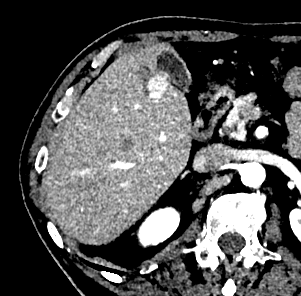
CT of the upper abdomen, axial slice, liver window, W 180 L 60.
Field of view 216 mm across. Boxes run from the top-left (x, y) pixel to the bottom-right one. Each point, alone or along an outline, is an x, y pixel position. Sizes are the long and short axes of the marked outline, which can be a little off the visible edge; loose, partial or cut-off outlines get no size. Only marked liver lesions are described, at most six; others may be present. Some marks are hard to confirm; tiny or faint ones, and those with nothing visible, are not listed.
There is a lobulated heterogeneous lesion in the liver, measuring about 26 by 18 mm overall. Its outline is notched, as when neighboring lesions touch. Outline: 143,66 146,66 153,75 160,74 167,77 168,82 166,88 158,98 152,99 147,96 147,83 143,82 138,75 139,69.